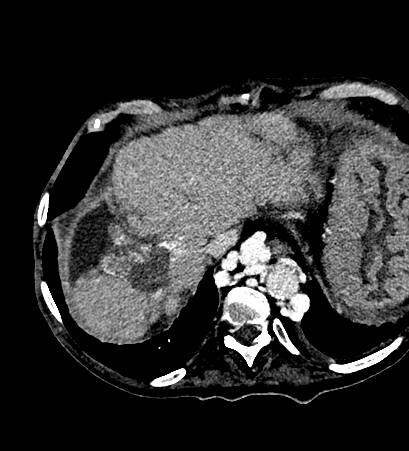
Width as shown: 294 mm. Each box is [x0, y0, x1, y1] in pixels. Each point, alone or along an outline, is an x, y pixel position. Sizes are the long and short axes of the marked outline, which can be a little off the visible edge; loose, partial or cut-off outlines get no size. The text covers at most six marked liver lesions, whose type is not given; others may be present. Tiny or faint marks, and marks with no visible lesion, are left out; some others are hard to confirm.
CT abdomen, portal venous phase, axial image, narrow liver window (level 80, width 160 HU).
FINDINGS: A hypoattenuating lesion is seen in the right hepatic lobe. It measures about 50 HU against about 85 HU in the liver around it. It enhances only in part, measuring from about 30 to 90 HU. Position: (149, 272).
IMPRESSION: Hypoattenuating lesion in the right hepatic lobe.